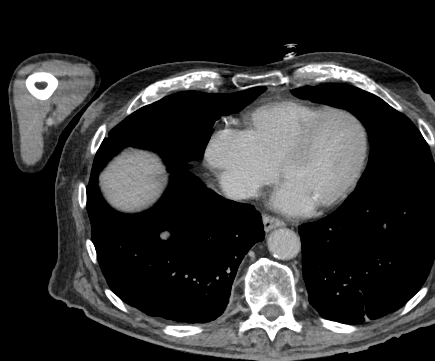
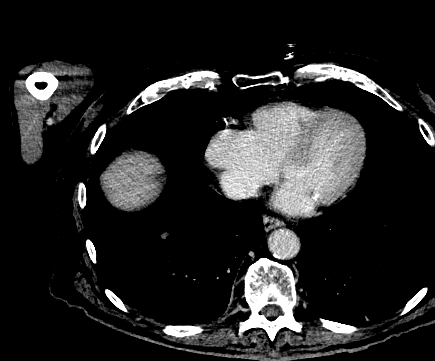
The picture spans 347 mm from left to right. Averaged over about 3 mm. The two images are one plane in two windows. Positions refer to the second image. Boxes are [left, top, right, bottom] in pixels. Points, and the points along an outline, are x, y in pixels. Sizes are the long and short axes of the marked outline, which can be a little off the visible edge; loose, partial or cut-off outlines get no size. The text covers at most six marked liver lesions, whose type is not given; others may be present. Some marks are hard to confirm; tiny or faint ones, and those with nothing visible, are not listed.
CT of the upper abdomen, portal venous phase, transverse slice, soft-tissue window, then liver window.
Description: Hypoattenuating lesion in the right lobe. It is hypoattenuating to the liver parenchyma by about 45 HU (25 versus 70 HU). Location on the image: (160, 178).
Conclusion: Hypoattenuating lesion in the right lobe on this slice.